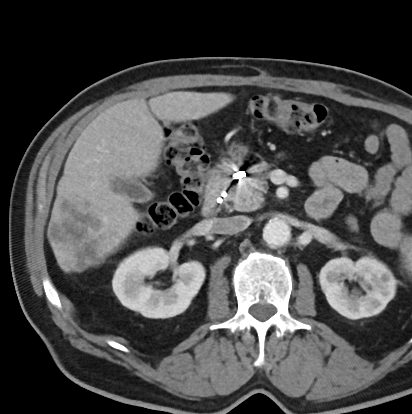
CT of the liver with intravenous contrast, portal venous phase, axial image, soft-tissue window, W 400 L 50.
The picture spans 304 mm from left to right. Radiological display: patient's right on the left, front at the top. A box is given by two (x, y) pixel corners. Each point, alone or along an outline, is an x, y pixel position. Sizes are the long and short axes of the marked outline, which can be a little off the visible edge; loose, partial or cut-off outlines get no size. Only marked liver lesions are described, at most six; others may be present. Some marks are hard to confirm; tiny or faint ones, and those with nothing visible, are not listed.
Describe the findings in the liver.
A hypoattenuating mass lesion is seen in the right hepatic lobe; it measures about 5.3 x 3.7 cm on this slice.
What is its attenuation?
It measures about 55 HU against about 100 HU in the liver around it. It enhances only in part, measuring from about 30 to 85 HU.
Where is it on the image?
Its edge follows (64, 199) (80, 205) (88, 202) (90, 204) (89, 209) (100, 219) (101, 226) (94, 234) (96, 236) (101, 235) (104, 237) (101, 243) (102, 254) (98, 261) (79, 265) (69, 249) (64, 248) (52, 239) (50, 235) (50, 228) (51, 225) (60, 216) (58, 207) (60, 202).